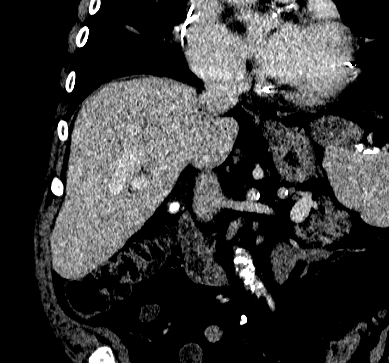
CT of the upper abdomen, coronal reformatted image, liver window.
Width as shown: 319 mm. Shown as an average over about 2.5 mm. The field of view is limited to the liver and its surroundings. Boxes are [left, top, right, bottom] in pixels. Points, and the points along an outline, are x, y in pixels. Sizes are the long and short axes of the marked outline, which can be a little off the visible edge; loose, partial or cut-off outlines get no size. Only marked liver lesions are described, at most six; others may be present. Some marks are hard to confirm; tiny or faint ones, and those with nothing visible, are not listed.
There is a hypoattenuating mass lesion in the left lobe, subcapsular. It measures about 50 HU against about 100 HU in the liver around it. It may consist of adjoining lesions. It lies at (330, 128).